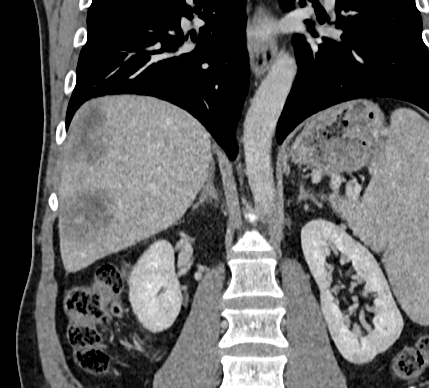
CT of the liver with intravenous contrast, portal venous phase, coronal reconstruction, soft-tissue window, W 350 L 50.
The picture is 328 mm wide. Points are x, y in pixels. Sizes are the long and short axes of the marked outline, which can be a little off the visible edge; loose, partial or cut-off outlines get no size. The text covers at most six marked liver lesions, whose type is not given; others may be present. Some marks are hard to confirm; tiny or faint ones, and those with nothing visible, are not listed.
- Findings: Two marked liver lesions are seen on this plane. (1) Poorly enhancing, hypoattenuating mass, 49 by 35 mm, in the right lobe, at (93, 209). (2) Hypoattenuating, poorly enhancing lesion in the right hepatic lobe, abutting the liver capsule, at (88, 145). Only its margin lies in this plane.
- Appearance: Lesion 1 measures about 50 HU against about 90 HU in the liver around it.
- Impression: Two liver lesions in the right lobe on this plane.